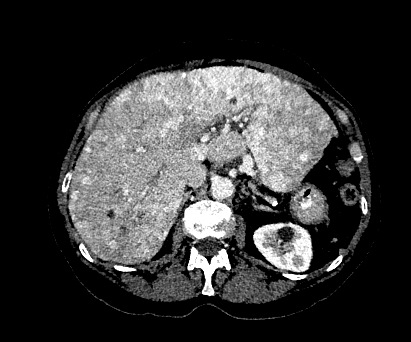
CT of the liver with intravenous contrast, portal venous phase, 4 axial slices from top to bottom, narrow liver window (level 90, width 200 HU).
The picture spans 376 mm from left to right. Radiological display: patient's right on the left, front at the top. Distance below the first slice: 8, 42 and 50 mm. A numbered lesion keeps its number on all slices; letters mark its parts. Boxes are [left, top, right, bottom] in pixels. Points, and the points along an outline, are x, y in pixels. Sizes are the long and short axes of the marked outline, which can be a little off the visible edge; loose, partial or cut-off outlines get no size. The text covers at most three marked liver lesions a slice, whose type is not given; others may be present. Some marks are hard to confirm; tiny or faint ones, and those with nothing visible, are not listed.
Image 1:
There are at least six marked areas on this slice; they are parts of at least three liver lesions. (1a) Part in the left lobe, at (252, 83). (1b) Faintly hypoattenuating part, in the liver, at (156, 115). (1c) Hypoattenuating part, in the left lobe, at (278, 116).
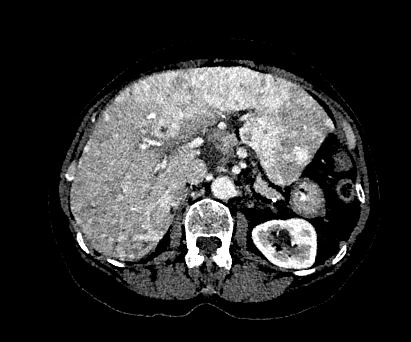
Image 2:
There are at least six marked areas on this slice; they are parts of at least three liver lesions. (1a) Heterogeneously enhancing part, in the left liver lobe, at (287, 148). (1b) Hypoattenuating part, in the left liver lobe, at (283, 117). (1c) Part in the left lobe, at (249, 87). Part 1a ranges from about 95 to 175 HU.
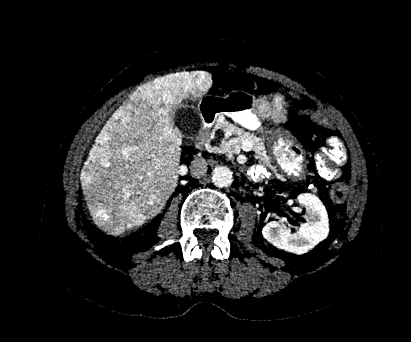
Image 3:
(2) Hyperattenuating lesion in the right hepatic lobe. Location on the image: (105, 214).
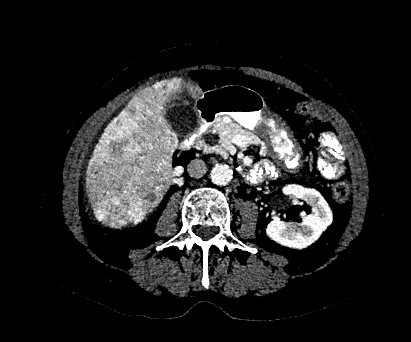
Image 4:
There are five marked areas on this slice; they are parts of two liver lesions. (3a) Hyperattenuating part in the right liver lobe, at (133, 214). It is larger on the slices above. (3b) Hypoattenuating part in the right liver lobe, at (149, 199). This slice passes near its lower end. (1a) Hyperattenuating part in the right lobe, toward the front, at (127, 126). This slice passes near its lower end. Part 3a measures about 135 HU against about 115 HU in the liver around it.
Conclusion: Six marked liver lesions are seen on these slices in both lobes.